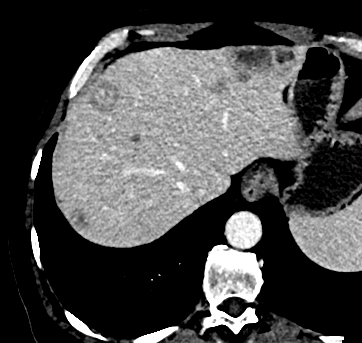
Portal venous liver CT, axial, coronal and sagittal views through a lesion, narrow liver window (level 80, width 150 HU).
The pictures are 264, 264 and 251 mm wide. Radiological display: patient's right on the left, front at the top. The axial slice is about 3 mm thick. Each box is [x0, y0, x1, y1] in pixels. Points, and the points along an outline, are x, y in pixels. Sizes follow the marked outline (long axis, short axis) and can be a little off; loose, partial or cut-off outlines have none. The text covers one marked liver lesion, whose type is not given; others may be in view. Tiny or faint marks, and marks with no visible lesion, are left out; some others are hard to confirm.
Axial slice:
A slightly hypoattenuating lesion is seen mainly in the right lobe; it measures about 24 x 23 mm on this slice. It is hypoattenuating to the liver parenchyma by about 10 HU (90 versus 100 HU). Position: [89, 81, 119, 112].
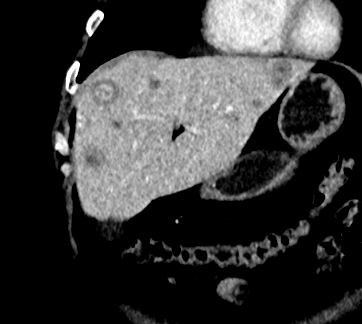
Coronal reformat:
24 x 21 mm. It lies within [89, 78, 119, 107].
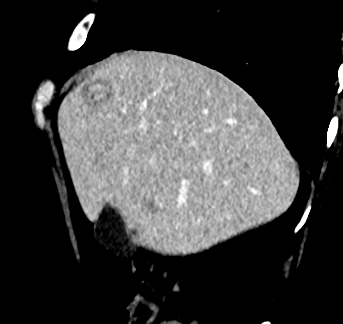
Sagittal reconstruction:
24 x 22 mm. It lies within [81, 78, 112, 107].
Impression: The lesion is 2.3 x 2.3 x 2.2 cm in extent (transverse x anteroposterior x craniocaudal), about 5.8 mL.